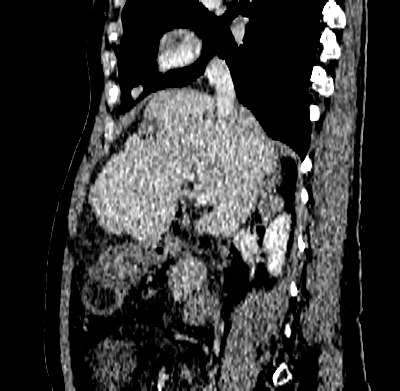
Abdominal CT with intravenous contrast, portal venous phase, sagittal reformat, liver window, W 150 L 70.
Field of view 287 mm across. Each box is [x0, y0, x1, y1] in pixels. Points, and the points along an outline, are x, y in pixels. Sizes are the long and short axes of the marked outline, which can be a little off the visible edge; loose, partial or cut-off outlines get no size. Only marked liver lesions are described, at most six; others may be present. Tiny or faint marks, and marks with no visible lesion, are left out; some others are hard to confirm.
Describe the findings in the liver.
A hypoattenuating lesion is seen in the liver; it measures about 15 by 11 mm on this plane.
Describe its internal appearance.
Its attenuation is about 65 HU; the adjacent liver is about 90 HU.
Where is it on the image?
Position: [141, 117, 155, 136].